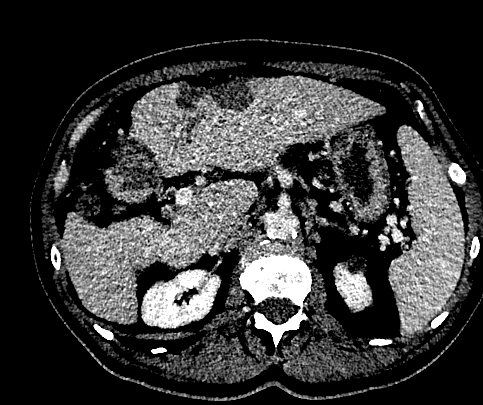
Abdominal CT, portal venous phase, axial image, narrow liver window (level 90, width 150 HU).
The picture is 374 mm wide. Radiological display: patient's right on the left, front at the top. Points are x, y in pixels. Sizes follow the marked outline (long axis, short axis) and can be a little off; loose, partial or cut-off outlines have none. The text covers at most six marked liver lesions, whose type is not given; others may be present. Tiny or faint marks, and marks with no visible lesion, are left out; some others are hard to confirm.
Findings: This slice shows two marked areas that join into one lesion outside it. (1a) Poorly enhancing, hypoattenuating part, 6.0 x 2.6 cm overall, mostly in the left hepatic lobe, subcapsular, at (235, 94). (1b) Hypoattenuating part, in the right lobe, at (133, 175). Part 1a is hypoattenuating to the liver parenchyma by about 55 HU (45 versus 100 HU). Its outline is notched, as when neighboring lesions touch.